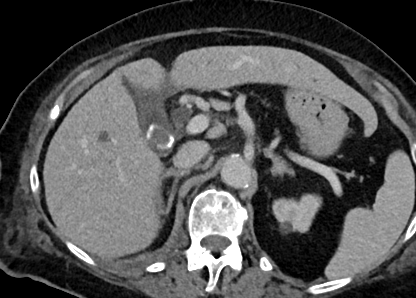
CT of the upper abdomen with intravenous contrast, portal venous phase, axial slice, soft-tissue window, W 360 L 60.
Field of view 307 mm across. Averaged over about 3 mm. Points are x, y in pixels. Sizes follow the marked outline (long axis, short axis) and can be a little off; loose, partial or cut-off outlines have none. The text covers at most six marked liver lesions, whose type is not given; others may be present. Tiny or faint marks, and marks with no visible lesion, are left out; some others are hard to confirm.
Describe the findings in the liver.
Hypoattenuating lesion in the right liver lobe, about 9 mm.
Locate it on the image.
It lies at (103, 137).